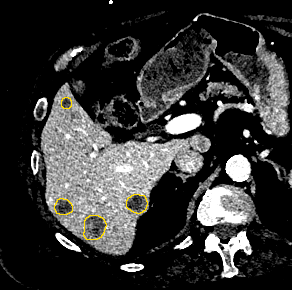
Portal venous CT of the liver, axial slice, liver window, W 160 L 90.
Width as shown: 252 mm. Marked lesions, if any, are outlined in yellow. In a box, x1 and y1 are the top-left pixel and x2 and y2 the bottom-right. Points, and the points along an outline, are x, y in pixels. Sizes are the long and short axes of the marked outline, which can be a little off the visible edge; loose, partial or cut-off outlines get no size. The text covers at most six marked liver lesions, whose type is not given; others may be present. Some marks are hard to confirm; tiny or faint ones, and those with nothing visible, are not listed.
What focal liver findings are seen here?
Four marked liver lesions are seen on this slice. (1) Hypoattenuating focal lesion, 2.2 x 1.8 cm, in the right liver lobe, posteriorly, at (94, 226). (2) 1.7 x 1.6 cm poorly enhancing, hypoattenuating lesion in the right lobe, toward the back, at (136, 203). (3) Hypoattenuating, poorly enhancing lesion, 1.5 x 1.3 cm, in the right liver lobe, toward the back, at (63, 206). (4) 0.9 cm hypoattenuating lesion in the right hepatic lobe, at (66, 103).
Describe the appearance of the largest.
Lesion 1 is hypoattenuating to the liver parenchyma by about 45 HU (65 versus 110 HU).